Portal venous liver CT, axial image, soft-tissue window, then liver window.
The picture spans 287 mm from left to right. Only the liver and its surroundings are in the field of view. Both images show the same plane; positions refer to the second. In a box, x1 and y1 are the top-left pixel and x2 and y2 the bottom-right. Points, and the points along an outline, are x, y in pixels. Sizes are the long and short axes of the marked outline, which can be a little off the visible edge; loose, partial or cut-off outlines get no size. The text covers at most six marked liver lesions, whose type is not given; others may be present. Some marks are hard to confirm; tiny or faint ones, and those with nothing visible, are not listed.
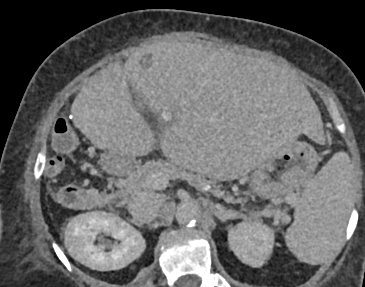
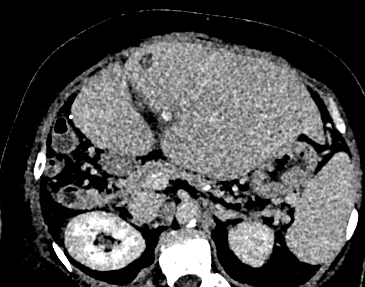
Description: A poorly enhancing, hypoattenuating lesion is seen in the liver; it measures about 12 by 10 mm on this slice. It is hypoattenuating to the liver parenchyma by about 35 HU (50 versus 85 HU). Outline: 145,54 150,54 152,58 150,66 146,68 144,68 140,64 140,60 142,56.
Summary: Poorly enhancing, hypoattenuating lesion, 1.2 cm, in the liver.